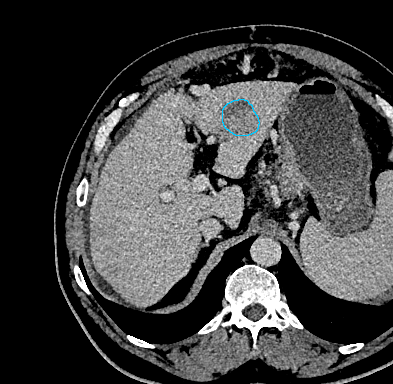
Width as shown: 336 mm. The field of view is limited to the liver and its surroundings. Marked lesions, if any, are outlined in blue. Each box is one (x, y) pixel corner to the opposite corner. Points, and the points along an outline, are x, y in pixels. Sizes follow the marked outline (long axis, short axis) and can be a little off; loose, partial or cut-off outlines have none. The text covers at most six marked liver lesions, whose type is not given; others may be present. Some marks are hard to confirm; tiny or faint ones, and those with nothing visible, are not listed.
Abdominal CT with intravenous contrast, portal venous phase, transverse slice, liver window.
- Findings: This slice shows a round hypoattenuating lesion in the left liver lobe, about 3.3 x 2.9 cm.
- Appearance: It measures about 60 HU against about 80 HU in the liver around it.
- Impression: Round hypoattenuating lesion in the left liver lobe, up to 3.3 cm here.